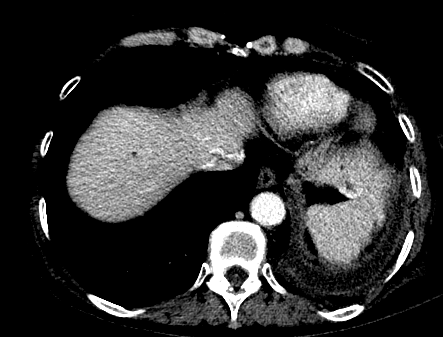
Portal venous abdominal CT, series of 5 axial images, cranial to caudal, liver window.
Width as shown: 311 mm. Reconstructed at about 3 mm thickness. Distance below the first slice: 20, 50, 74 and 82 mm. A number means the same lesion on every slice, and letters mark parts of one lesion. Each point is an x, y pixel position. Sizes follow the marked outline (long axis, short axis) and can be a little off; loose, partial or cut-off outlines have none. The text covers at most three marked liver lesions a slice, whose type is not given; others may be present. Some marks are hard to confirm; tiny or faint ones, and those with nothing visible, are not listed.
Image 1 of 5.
(1) Hypoattenuating lesion in the right hepatic lobe, about 0.4 cm. It is too small to characterize. Position: (134, 154).
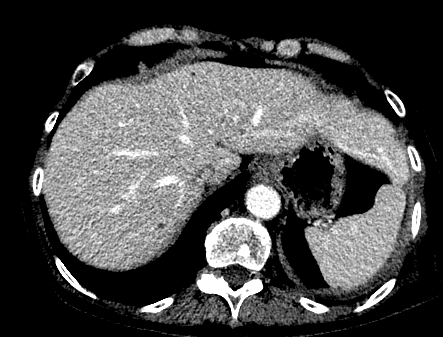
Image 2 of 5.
(2) There is a hypoattenuating lesion in the right liver lobe, posteriorly, measuring about 0.5 cm. At this size it is too small to characterize. It lies at (160, 225).
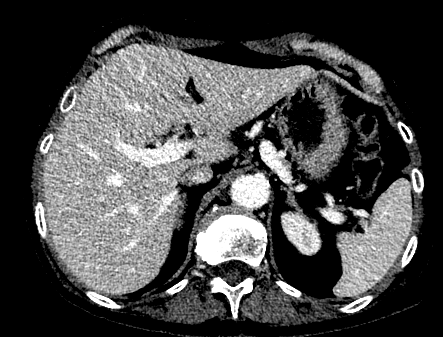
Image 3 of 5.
No focal liver lesion is marked on this slice. Liver attenuation is about 110 HU.
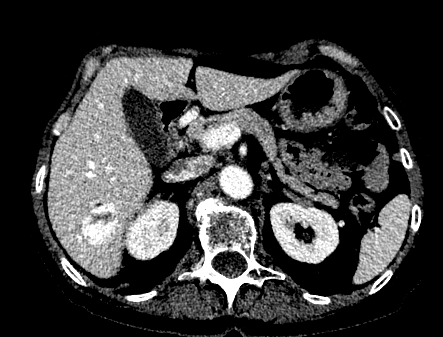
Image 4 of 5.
(3) Mass lesion with heterogeneous enhancement in the right lobe, posteriorly, about 3.3 x 2.9 cm.
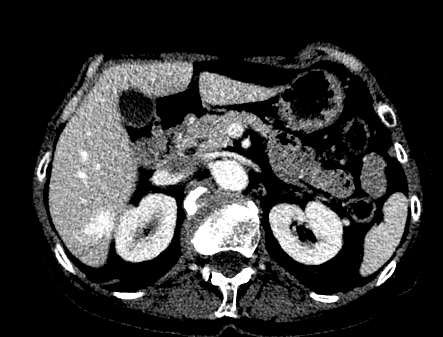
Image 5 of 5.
(3) There is a hyperattenuating focal lesion in the right hepatic lobe, posteriorly, measuring about 2.3 x 1.8 cm. Its attenuation is about 160 HU; the adjacent liver is about 115 HU.
Conclusion: These slices show three marked liver lesions in the right lobe. The largest has a longest axial diameter of 34 mm over all slices, spans 23 mm from top to bottom and holds about 8.1 mL.